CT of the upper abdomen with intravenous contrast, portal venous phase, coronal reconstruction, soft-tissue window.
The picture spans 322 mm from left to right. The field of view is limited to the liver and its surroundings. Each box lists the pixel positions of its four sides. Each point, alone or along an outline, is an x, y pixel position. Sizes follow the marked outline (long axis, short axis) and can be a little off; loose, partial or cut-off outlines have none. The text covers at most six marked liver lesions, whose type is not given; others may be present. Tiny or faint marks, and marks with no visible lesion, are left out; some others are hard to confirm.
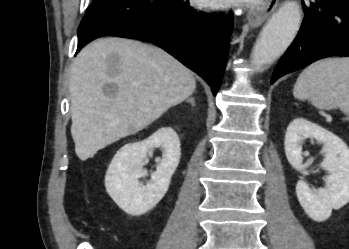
Description: At least three marked liver lesions are seen on this plane. (1) 2.4 x 1.5 cm oval hypoattenuating focal lesion in the right hepatic lobe, outline (111, 52) (116, 52) (119, 54) (121, 58) (121, 71) (119, 74) (113, 77) (108, 76) (106, 74) (107, 70) (106, 58) (108, 54). (2) Round hypoattenuating, poorly enhancing lesion, 1.6 x 1.5 cm, in the right liver lobe, outline (110, 82) (115, 83) (118, 87) (118, 91) (115, 97) (107, 97) (104, 95) (102, 91) (102, 86) (105, 83). (3) 0.8 cm hypoattenuating focal lesion in the right hepatic lobe, subcapsular, outline (130, 125) (133, 125) (135, 127) (135, 130) (132, 132) (128, 130) (128, 127). Lesion 1 is hypoattenuating to the liver parenchyma by about 35 HU (70 versus 105 HU).
IMPRESSION: Multiple liver lesions in the right lobe, up to 2.4 cm here. All are hypoattenuating to the liver.